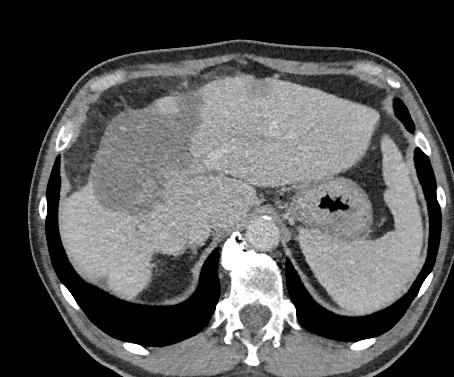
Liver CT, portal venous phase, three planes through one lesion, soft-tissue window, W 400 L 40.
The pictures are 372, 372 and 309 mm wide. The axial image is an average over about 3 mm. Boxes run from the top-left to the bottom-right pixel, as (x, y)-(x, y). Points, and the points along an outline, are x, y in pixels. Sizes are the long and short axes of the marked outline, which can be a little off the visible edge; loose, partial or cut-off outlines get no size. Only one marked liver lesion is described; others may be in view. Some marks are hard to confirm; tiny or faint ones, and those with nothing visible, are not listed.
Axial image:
An ovoid hypoattenuating lesion is seen in the left hepatic lobe, abutting the liver capsule; it measures about 22 x 16 mm on this slice. It measures about 70 HU against about 105 HU in the liver around it. It lies within (246, 78)-(272, 97).
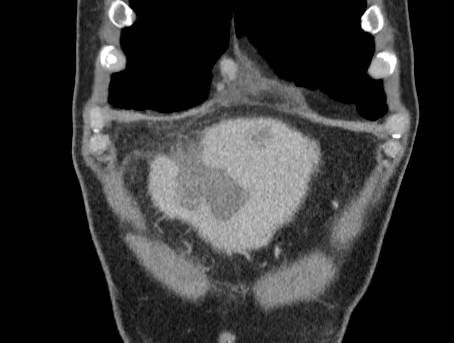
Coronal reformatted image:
Location on the image: (259, 136).
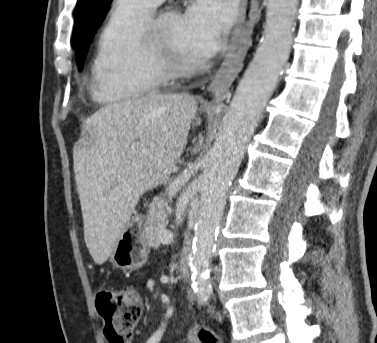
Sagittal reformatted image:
Location on the image: (88, 136).
Summary: Ovoid hypoattenuating lesion in the left hepatic lobe.